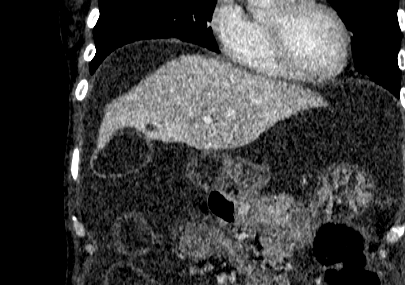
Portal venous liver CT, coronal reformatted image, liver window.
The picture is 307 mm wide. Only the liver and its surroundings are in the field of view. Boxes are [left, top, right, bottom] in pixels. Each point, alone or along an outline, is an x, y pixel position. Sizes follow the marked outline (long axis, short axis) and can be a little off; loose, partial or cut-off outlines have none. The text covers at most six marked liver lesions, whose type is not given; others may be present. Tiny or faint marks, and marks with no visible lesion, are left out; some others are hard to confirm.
Findings: An oval hypoattenuating, poorly enhancing focal lesion is seen in the liver; it measures about 1.0 x 0.8 cm on this plane. It measures about 50 HU against about 115 HU in the liver around it. It is well defined. Its bounding box is [145, 123, 157, 132].
IMPRESSION: Oval hypoattenuating, poorly enhancing focal lesion in the liver, up to 1.0 cm here.